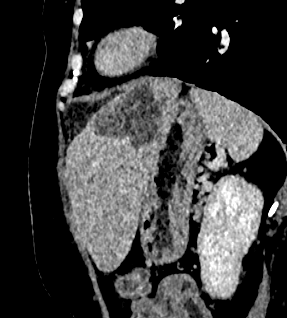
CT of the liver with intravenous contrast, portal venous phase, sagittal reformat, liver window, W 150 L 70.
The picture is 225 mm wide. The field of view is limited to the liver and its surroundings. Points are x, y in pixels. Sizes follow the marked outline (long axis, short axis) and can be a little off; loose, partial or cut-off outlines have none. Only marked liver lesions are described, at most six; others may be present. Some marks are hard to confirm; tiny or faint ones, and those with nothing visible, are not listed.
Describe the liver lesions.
There is a hypoattenuating, poorly enhancing lesion in the liver, measuring about 58 x 45 mm.
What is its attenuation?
It is hypoattenuating to the liver parenchyma by about 35 HU (45 versus 80 HU).